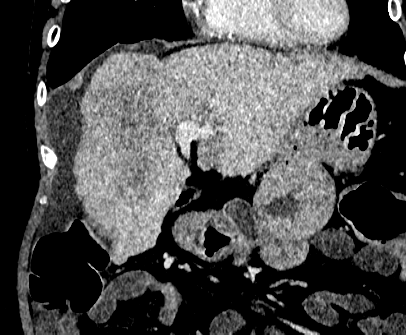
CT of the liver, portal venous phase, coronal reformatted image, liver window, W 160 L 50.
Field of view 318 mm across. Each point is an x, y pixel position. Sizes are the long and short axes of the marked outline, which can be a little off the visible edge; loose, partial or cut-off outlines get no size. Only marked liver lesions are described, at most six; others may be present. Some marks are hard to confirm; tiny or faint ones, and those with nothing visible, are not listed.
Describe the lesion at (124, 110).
Large lobulated faintly hypoattenuating mass lesion in the liver. Its attenuation is about 60 HU; the adjacent liver is about 70 HU. It may consist of adjoining lesions.
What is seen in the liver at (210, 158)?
Mildly hypoattenuating focal lesion in the left hepatic lobe, abutting the liver capsule. It is hypoattenuating to the liver parenchyma by about 15 HU (55 versus 70 HU).